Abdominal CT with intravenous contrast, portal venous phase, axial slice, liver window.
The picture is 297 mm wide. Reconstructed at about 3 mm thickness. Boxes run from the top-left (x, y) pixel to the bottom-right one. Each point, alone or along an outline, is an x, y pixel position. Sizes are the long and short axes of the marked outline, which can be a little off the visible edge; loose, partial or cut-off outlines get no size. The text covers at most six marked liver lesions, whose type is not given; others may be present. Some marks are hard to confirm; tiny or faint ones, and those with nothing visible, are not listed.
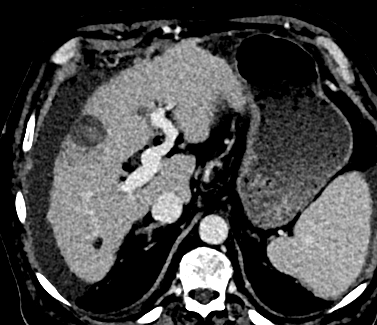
This slice shows three marked liver lesions. (1) Rounded poorly enhancing, hypoattenuating mass lesion, 3.0 x 2.8 cm, mostly in the right hepatic lobe, outline 84,114 94,116 100,120 106,131 104,139 98,144 89,148 77,145 70,138 69,134 75,121 81,115. (2) Poorly enhancing, hypoattenuating lesion, 1.0 x 0.9 cm, in the liver, outline 140,106 146,108 147,112 145,116 140,116 136,113 136,110. (3) 1.0 x 0.7 cm hypoattenuating lesion in the right lobe, toward the back, outline 97,237 100,237 102,240 101,245 98,249 96,249 93,246 93,242. Lesion 1's attenuation is about 40 HU; the adjacent liver is about 90 HU.